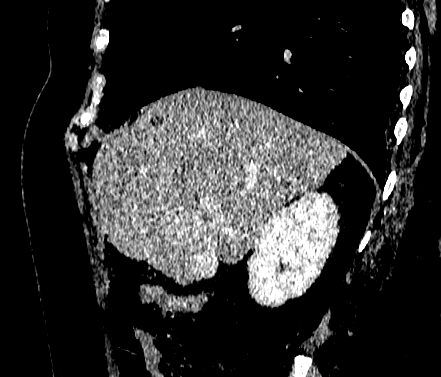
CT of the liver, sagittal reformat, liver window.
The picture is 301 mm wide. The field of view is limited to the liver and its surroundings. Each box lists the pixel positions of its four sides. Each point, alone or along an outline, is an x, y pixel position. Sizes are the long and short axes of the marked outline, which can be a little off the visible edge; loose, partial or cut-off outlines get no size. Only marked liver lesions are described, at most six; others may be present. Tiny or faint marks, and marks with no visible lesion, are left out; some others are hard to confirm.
- Findings: Hypoattenuating lesion in the liver, about 9 by 7 mm. At this size it is too small to characterize.
- Position: left=151, top=116, right=162, bottom=125.
- Impression: Hypoattenuating lesion, 9 mm, in the liver.